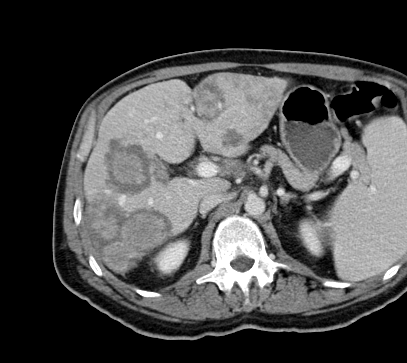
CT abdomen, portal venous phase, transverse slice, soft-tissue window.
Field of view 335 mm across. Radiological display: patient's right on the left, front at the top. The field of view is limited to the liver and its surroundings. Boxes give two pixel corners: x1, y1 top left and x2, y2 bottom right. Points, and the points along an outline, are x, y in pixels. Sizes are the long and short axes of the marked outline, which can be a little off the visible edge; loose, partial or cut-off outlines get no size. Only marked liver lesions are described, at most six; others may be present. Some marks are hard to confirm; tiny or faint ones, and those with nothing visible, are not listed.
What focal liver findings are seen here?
There are six marked areas on this slice; they are parts of four liver lesions. (1a) Large hypoattenuating part, in the right liver lobe, at (112, 234). (1b) Poorly enhancing, hypoattenuating part, 4.9 x 4.0 cm, in the right hepatic lobe, outline 112,139 120,139 128,143 139,145 147,155 153,160 154,166 152,169 150,183 148,186 139,192 120,193 116,191 109,184 107,167 105,164 105,154 108,151 109,142. (2) Hypoattenuating focal lesion, mostly in the left hepatic lobe, at (208, 99). (3) Rounded hypoattenuating, poorly enhancing focal lesion, 1.8 x 1.5 cm, in the left hepatic lobe, outline 231,129 235,130 243,137 243,141 236,146 223,144 224,135 228,130. (1c) Hypoattenuating part in the left lobe, at (252, 101). (4) Hypoattenuating lesion in the right hepatic lobe, at (160, 175).
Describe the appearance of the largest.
Part 1a measures about 65 HU against about 110 HU in the liver around it.